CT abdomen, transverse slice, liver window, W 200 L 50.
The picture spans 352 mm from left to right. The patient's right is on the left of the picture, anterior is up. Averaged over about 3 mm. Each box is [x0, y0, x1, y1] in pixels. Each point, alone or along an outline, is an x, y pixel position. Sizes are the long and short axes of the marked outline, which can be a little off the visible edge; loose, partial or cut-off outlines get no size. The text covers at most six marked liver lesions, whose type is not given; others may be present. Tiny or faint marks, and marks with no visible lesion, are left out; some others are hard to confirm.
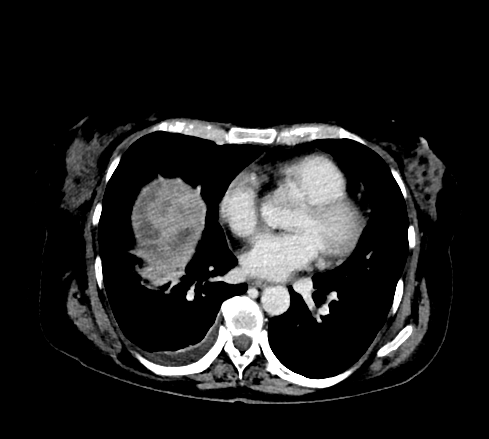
Findings: This slice shows three marked areas that join into one lesion outside it. (1a) Hypoattenuating part, mostly in the right hepatic lobe, at (148, 233). This slice passes near its upper end. (1b) Hypoattenuating part in the right lobe, subcapsular, at (149, 197). It is larger on the slices below. (1c) Mildly hypoattenuating part, in the liver, at (165, 207). This slice passes near its upper end. Part 1a is hypoattenuating to the liver parenchyma by about 25 HU (35 versus 60 HU). Its outline is notched, as when neighboring lesions touch.